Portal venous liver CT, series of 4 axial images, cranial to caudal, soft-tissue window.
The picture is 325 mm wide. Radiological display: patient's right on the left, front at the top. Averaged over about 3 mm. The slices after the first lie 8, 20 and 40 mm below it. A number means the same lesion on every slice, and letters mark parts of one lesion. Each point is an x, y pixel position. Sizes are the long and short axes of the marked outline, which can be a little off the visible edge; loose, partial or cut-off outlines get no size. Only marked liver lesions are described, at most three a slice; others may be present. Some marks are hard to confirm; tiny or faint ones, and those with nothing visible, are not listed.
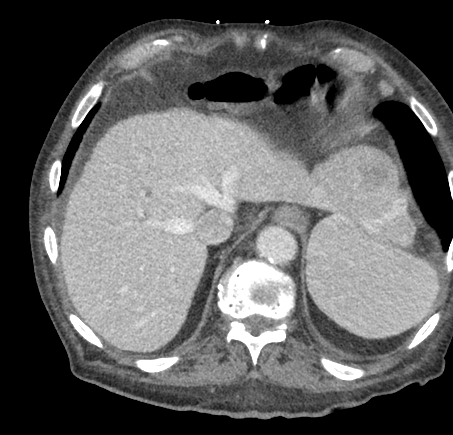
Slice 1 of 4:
(1) This slice shows a round hypoattenuating lesion mostly in the left hepatic lobe, about 52 by 50 mm. It is hypoattenuating to the liver parenchyma by about 25 HU (105 versus 130 HU).
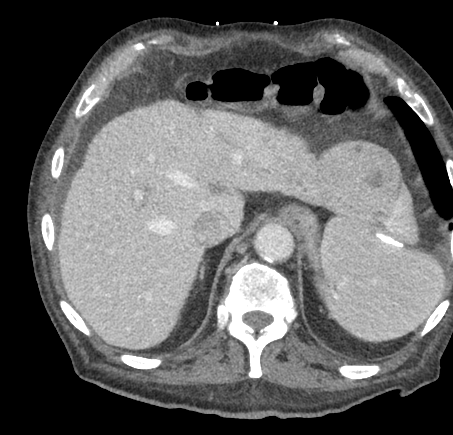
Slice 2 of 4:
(1) Heterogeneously enhancing lesion mainly in the left lobe, subcapsular, about 63 by 50 mm.
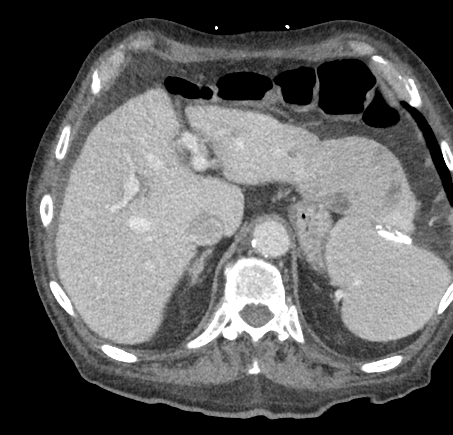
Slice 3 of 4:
Two marked liver lesions are seen on this slice. (1) Large heterogeneously enhancing mass mostly in the left hepatic lobe, abutting the liver capsule, at (365, 180). (2) 7 mm hypoattenuating lesion in the left liver lobe, at (292, 153). Lesion 2 is too small to characterize. Lesion 1 ranges from about 60 to 125 HU.
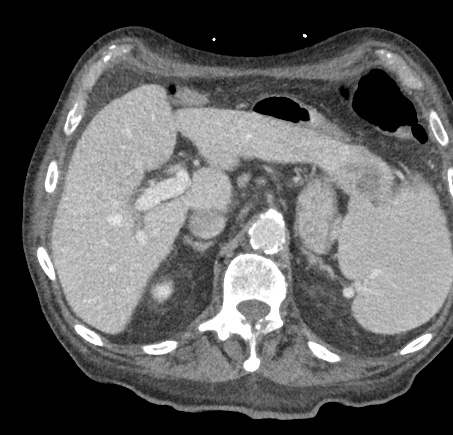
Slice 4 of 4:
(1) This slice shows a hypoattenuating lesion in the left lobe. This slice passes near its lower end. It is hypoattenuating to the liver parenchyma by about 25 HU (90 versus 115 HU). It enhances unevenly, from about 55 to 120 HU. Position: (367, 177).
IMPRESSION: Two marked liver lesions are seen on these slices in the left lobe.